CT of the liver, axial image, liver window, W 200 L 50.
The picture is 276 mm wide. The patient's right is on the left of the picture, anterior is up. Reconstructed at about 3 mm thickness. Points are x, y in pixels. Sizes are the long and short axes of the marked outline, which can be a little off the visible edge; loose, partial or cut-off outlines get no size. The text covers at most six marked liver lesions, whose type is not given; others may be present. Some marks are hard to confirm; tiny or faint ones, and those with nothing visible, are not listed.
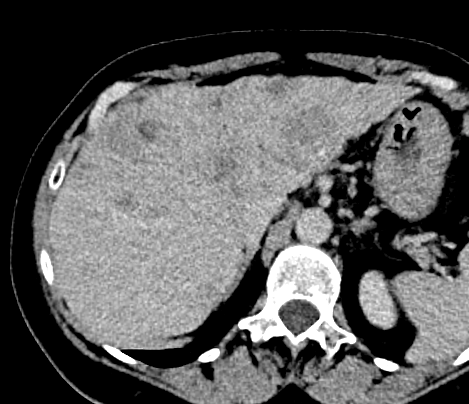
This slice shows at least six marked areas, which belong to at least five liver lesions. (1) 36 by 31 mm rounded mildly hypoattenuating mass mostly in the left hepatic lobe, at (307, 129). (2a) Faintly hypoattenuating part in the right lobe, anteriorly, at (122, 135). It is larger on the slices below. (3) Faintly hypoattenuating focal lesion in the liver, at (223, 166). (4) 12 by 9 mm ovoid hypoattenuating focal lesion in the left hepatic lobe, at (278, 86). (2b) Mildly hypoattenuating part, in the liver, at (217, 98). This slice passes near its upper end. (5) 10 by 9 mm hypoattenuating lesion in the right lobe, at (125, 201). Lesion 1 measures about 65 HU against about 80 HU in the liver around it.